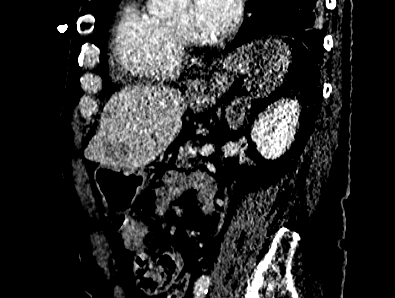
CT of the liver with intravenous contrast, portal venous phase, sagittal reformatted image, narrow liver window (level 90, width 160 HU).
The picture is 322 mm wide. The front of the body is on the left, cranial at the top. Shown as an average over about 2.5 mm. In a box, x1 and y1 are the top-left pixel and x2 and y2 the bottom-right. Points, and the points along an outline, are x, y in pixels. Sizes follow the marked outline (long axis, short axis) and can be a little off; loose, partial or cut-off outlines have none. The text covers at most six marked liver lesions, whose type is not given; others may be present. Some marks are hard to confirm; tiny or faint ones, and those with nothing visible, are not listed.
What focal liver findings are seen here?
Hypoattenuating lesion in the left lobe.
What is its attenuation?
It measures about 75 HU against about 100 HU in the liver around it.
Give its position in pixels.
It lies at (119, 150).